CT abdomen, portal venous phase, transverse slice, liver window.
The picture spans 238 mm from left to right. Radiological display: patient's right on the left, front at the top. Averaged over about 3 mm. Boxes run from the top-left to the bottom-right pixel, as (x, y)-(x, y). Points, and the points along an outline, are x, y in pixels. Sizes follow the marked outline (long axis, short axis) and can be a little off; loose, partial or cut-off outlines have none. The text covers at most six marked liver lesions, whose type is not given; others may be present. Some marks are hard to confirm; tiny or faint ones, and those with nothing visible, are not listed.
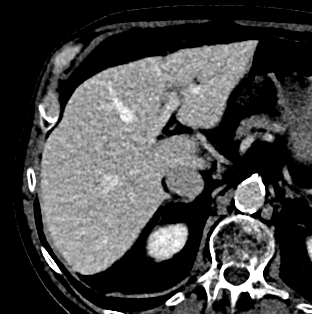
FINDINGS: Hypoattenuating lesion in the left liver lobe, about 6 by 4 mm. It is too small to characterize. It lies within (193, 77)-(199, 84).
Conclusion: Hypoattenuating lesion in the left liver lobe, up to 6 mm here.